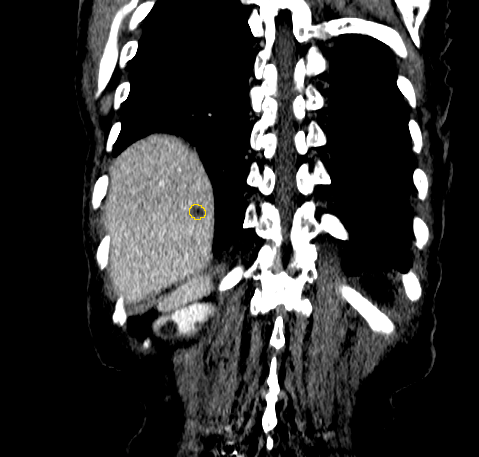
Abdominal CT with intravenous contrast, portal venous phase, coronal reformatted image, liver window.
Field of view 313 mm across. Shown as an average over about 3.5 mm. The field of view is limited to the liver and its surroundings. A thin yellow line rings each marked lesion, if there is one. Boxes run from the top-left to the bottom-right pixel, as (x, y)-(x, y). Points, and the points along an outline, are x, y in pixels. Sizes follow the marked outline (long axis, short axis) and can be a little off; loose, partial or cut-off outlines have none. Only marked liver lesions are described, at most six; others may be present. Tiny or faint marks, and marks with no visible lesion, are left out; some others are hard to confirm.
There is a hypoattenuating focal lesion in the right liver lobe, measuring about 10 by 9 mm. It measures about 40 HU against about 95 HU in the liver around it. It is well circumscribed.